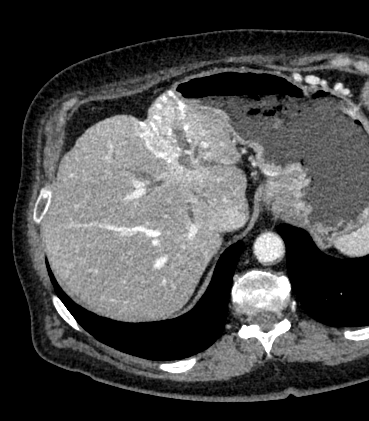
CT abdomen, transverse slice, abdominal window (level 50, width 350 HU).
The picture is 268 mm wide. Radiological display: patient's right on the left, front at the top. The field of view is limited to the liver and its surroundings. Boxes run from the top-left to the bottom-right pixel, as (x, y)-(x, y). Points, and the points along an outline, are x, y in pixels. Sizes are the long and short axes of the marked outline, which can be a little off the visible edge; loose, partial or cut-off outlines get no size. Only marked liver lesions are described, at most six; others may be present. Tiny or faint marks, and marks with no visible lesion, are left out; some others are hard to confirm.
Round hypoattenuating lesion in the liver, about 1.1 x 0.9 cm. It measures about 50 HU against about 120 HU in the liver around it. Its outline runs through (183, 153) (189, 155) (192, 160) (189, 166) (184, 166) (179, 162) (179, 157).